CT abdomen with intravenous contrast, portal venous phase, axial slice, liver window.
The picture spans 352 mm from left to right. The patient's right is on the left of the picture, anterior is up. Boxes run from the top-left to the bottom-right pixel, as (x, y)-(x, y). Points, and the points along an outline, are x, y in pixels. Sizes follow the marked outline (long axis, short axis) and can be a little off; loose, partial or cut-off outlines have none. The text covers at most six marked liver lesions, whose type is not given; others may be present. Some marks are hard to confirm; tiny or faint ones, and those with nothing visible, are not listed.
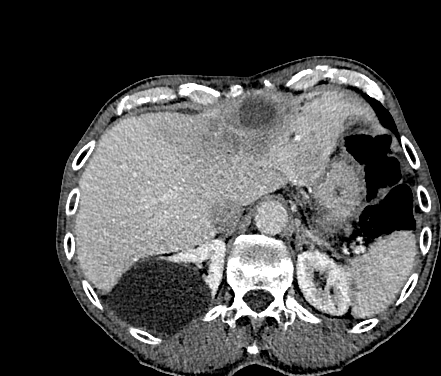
Large hypoattenuating lesion mainly in the left lobe. This slice passes near its upper end. It is hypoattenuating to the liver parenchyma by about 25 HU (65 versus 90 HU). Location on the image: (250, 128).